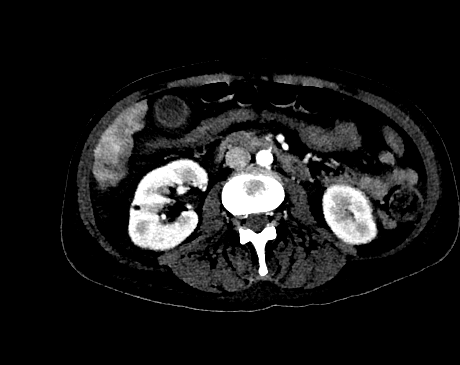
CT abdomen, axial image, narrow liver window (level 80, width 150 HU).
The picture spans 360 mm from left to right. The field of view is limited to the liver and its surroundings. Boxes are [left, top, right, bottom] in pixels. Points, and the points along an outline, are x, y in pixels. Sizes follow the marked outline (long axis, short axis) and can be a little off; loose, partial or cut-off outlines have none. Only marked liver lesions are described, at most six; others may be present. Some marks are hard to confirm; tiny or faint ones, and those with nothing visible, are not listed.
On this image: A hypoattenuating mass lesion is seen in the right liver lobe. This slice passes near its lower end. Its attenuation is about 60 HU; the adjacent liver is about 90 HU. It could be a cluster of lesions or two adjacent lesions that have merged. It lies at (113, 165).
Conclusion: Hypoattenuating mass lesion in the right liver lobe on this slice.